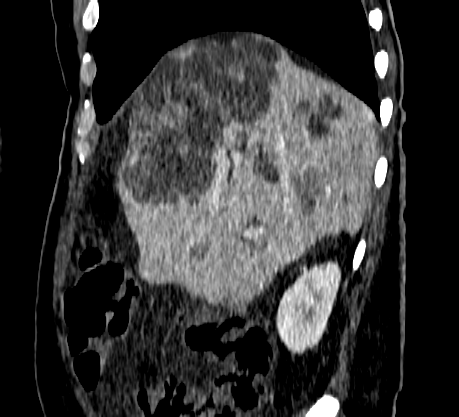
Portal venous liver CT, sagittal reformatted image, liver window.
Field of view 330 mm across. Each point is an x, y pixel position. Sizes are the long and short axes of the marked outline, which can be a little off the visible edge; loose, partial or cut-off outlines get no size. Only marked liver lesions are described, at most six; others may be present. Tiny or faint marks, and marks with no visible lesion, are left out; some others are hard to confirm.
This plane shows seven marked areas, which belong to six liver lesions. (1) Large lobulated hypoattenuating lesion mainly in the right lobe, abutting the liver capsule, at (228, 76). (2a) Lobulated hypoattenuating part in the right lobe, posteriorly, 34 x 31 mm overall, at (318, 119). (3) 32 x 21 mm oval hypoattenuating mass in the right liver lobe, posteriorly, at (308, 186). (2b) 30 x 18 mm hypoattenuating part in the right liver lobe, at (264, 165). (4) Hypoattenuating lesion, 14 x 12 mm, in the right lobe, at (199, 252). (5) Hypoattenuating focal lesion, 6 mm, in the right hepatic lobe, posteriorly, at (345, 200). Lesion 5 is too small to characterize. Lesion 1 measures about 45 HU against about 105 HU in the liver around it. It enhances only in part, measuring from about 25 to 75 HU. Its outline is notched, as when neighboring lesions touch.